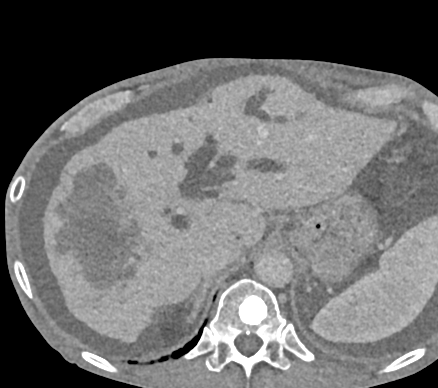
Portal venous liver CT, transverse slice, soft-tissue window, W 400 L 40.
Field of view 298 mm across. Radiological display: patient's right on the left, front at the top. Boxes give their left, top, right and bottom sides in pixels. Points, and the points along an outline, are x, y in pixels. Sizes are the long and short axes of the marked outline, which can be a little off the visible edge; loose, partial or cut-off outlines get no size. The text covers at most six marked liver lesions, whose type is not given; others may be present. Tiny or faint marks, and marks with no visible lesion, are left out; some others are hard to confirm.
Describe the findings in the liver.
A hypoattenuating, poorly enhancing lesion is seen in the right lobe; it measures about 86 by 62 mm on this slice.
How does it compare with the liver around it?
Its attenuation is about 45 HU; the adjacent liver is about 95 HU.
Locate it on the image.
It lies within left=53, top=163, right=147, bottom=288.